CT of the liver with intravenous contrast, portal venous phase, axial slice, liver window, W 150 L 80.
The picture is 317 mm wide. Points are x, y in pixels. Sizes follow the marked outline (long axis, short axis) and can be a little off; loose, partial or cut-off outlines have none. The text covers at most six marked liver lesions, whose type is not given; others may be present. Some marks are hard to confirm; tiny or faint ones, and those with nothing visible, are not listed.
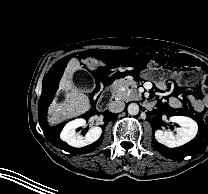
Findings: There is a hypoattenuating, poorly enhancing lesion in the right hepatic lobe. It measures about 40 HU against about 95 HU in the liver around it. Location on the image: (61, 96).
Conclusion: Hypoattenuating, poorly enhancing lesion in the right hepatic lobe.